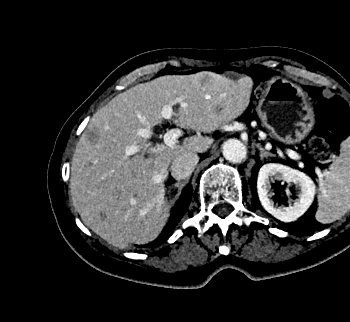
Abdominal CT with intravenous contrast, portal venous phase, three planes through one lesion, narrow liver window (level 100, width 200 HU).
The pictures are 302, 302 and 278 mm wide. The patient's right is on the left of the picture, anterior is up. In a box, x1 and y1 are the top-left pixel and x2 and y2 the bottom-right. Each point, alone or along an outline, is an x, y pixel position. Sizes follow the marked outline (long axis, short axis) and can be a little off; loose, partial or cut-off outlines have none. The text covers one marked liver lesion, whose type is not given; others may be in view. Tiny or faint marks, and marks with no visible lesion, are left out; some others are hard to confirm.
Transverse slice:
Round hypoattenuating lesion in the right liver lobe, about 14 x 12 mm. It measures about 90 HU against about 115 HU in the liver around it. Its edge follows 91,129 95,129 98,132 99,138 96,143 92,143 86,138 86,132.
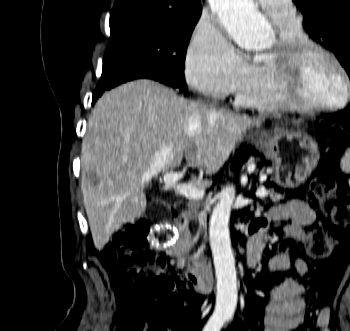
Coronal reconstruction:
14 x 12 mm. Its outline runs through 87,171 96,171 99,178 99,182 97,184 88,184 86,182 85,174 87,173.
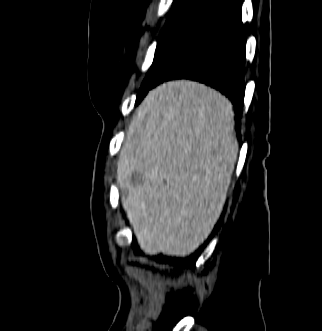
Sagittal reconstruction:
14 x 13 mm. Its edge follows 132,171 140,171 140,173 143,176 143,182 141,184 131,184 129,180 129,176 132,173.
Impression: The lesion is 1.3 x 1.3 x 1.2 cm in extent (transverse x anteroposterior x craniocaudal), about 1.2 mL.